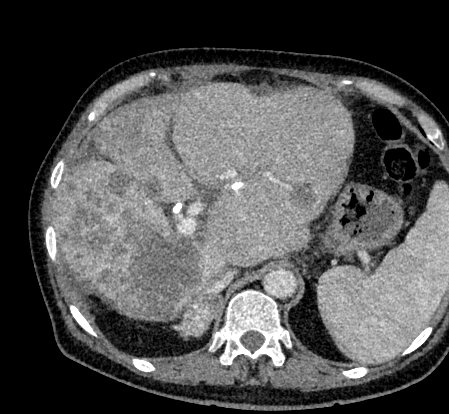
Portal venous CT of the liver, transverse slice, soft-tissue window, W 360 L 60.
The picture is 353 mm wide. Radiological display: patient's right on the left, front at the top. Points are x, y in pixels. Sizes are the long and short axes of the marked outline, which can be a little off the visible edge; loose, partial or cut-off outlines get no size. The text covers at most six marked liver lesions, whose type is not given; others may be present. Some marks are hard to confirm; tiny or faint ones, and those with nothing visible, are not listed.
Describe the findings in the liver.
There are five marked areas on this slice; they are parts of three liver lesions. (1a) Large lobulated hypoattenuating part, mostly in the right hepatic lobe, at (113, 235). (2) 2.1 x 2.0 cm round hypoattenuating, poorly enhancing focal lesion in the left lobe, at (302, 195). (1b) 1.7 x 1.6 cm hypoattenuating, poorly enhancing part in the liver, at (152, 188). (3) Hypoattenuating lesion, in the left hepatic lobe, abutting the liver capsule, at (259, 91). (1c) Hypoattenuating part, 0.7 cm, in the right liver lobe, at (70, 184).
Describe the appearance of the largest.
Part 1a measures about 70 HU against about 95 HU in the liver around it. It enhances only in part, measuring from about 35 to 115 HU. It may consist of adjoining lesions.